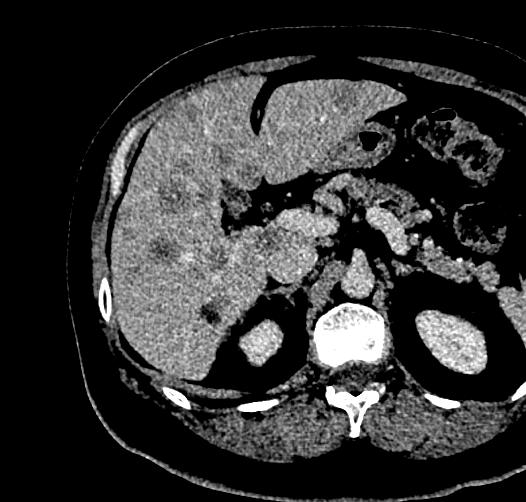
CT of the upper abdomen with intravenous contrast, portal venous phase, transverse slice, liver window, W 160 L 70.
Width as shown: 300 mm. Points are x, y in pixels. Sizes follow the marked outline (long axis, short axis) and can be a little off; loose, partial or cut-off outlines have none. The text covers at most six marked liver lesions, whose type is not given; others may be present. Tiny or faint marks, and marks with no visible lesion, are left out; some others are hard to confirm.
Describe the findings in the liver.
This slice shows at least nine marked areas, which belong to at least seven liver lesions. (1a) 22 x 21 mm round hypoattenuating part in the right hepatic lobe, at (172, 196). (2) Hypoattenuating lesion, 21 x 17 mm, in the right liver lobe, at (160, 251). (3) Round slightly hypoattenuating focal lesion, in the left lobe, subcapsular, at (344, 96). It is larger on the slices above. (1b) Hypoattenuating part, in the right hepatic lobe, at (218, 258). (4) 18 x 13 mm hypoattenuating lesion in the right lobe, at (211, 313). (5) 13 x 12 mm round hypoattenuating, poorly enhancing lesion in the liver, at (266, 241).
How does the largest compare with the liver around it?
Part 1a's attenuation is about 60 HU; the adjacent liver is about 80 HU.